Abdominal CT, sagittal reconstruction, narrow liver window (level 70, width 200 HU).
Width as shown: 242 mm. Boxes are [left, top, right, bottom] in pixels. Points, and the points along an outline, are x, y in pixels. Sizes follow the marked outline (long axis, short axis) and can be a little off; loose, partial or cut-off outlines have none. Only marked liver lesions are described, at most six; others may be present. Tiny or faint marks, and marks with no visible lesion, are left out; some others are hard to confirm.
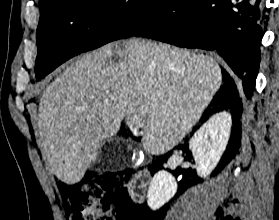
FINDINGS: A hypoattenuating lesion is seen in the liver; it measures about 19 by 13 mm on this plane. It measures about 55 HU against about 85 HU in the liver around it. Outline: 119,43 122,45 121,52 124,55 125,60 118,62 117,64 114,64 110,60 110,58 114,52 114,47.
Conclusion: Hypoattenuating lesion in the liver, up to 1.9 cm here.